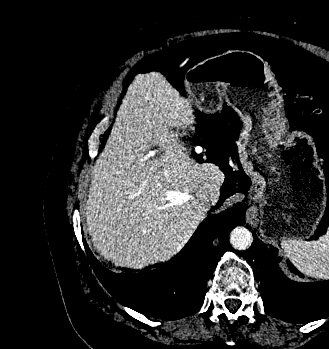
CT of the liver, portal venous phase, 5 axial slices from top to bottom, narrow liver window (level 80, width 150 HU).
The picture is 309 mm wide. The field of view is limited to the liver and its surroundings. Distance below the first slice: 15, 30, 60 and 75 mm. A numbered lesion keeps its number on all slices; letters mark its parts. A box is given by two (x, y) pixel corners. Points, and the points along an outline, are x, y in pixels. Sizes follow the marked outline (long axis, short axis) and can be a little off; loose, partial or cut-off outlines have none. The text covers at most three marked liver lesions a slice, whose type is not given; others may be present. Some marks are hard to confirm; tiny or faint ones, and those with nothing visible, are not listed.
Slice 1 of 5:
No focal liver lesion is marked on this slice. The liver measures about 100 HU.
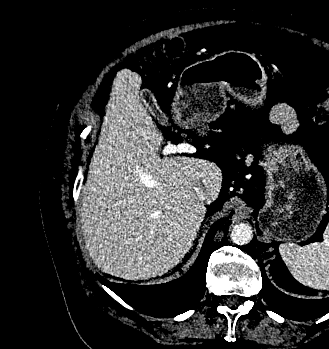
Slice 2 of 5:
No marked lesion here. The liver measures about 100 HU.
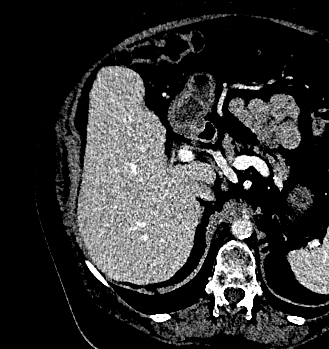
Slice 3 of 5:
No focal liver lesion is marked on this slice. Liver attenuation is about 100 HU.
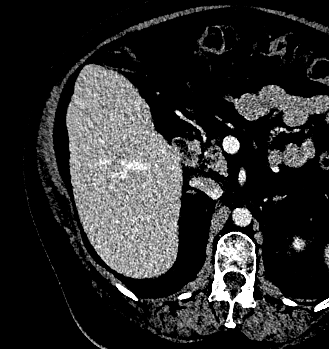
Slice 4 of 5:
No marked lesion here. The liver measures about 100 HU.
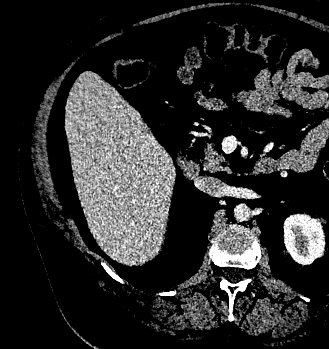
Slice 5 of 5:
No liver lesion is outlined on this slice. The liver measures about 100 HU.
Summary: No focal liver lesion is marked in this scan.